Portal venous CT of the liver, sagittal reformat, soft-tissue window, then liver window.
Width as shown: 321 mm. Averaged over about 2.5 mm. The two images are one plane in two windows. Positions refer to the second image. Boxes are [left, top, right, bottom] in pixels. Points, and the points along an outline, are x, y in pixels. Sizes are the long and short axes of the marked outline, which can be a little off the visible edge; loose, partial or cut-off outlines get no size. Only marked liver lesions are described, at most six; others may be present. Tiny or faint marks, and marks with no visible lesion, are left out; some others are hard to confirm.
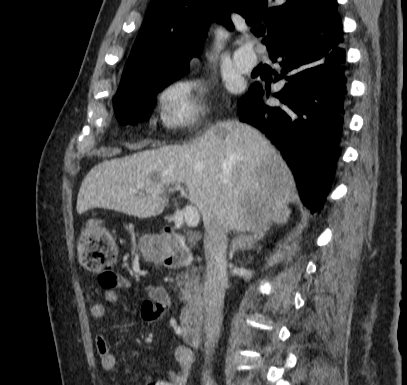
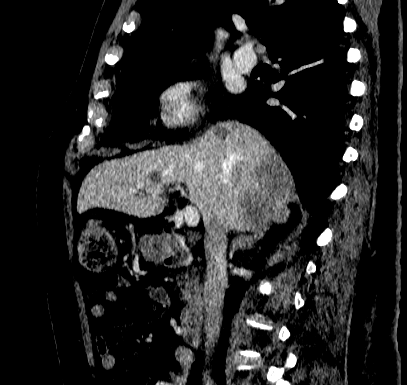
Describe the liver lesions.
This plane shows at least three marked liver lesions. (1) 6.7 x 4.0 cm hypoattenuating lesion in the liver, subcapsular, within [238, 151, 292, 232]. (2) Rounded poorly enhancing, hypoattenuating lesion, 1.0 x 1.0 cm, in the liver, within [216, 127, 228, 138]. (3) Rounded poorly enhancing, hypoattenuating focal lesion, 1.0 x 0.9 cm, in the liver, within [149, 171, 160, 183].
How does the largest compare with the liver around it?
Lesion 1's attenuation is about 60 HU; the adjacent liver is about 95 HU.